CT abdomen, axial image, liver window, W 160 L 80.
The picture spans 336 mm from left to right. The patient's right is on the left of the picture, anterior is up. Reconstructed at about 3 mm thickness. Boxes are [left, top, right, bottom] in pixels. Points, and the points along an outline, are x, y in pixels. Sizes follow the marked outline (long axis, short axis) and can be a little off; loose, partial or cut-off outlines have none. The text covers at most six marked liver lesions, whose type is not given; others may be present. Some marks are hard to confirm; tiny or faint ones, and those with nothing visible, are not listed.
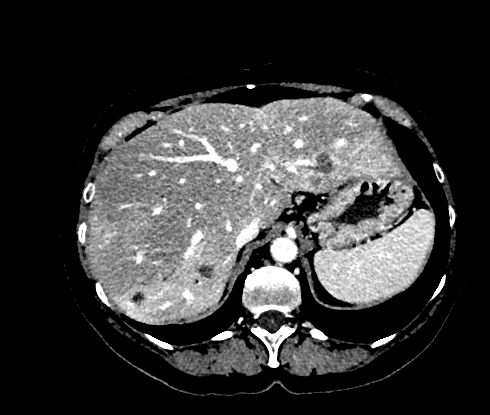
This slice shows at least three marked liver lesions. (1) Hypoattenuating focal lesion in the right liver lobe, toward the back, at (204, 271). This slice passes near its upper end. (2) Hypoattenuating lesion, 15 x 12 mm, in the left lobe, within [316, 154, 332, 174]. (3) 9 mm hypoattenuating lesion in the right liver lobe, posteriorly, within [132, 293, 143, 303]. Lesion 1's attenuation is about 55 HU; the adjacent liver is about 110 HU.